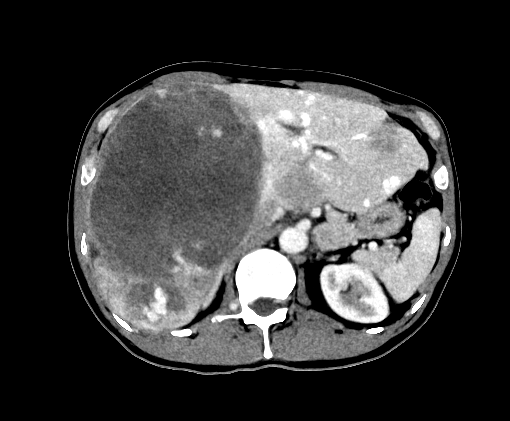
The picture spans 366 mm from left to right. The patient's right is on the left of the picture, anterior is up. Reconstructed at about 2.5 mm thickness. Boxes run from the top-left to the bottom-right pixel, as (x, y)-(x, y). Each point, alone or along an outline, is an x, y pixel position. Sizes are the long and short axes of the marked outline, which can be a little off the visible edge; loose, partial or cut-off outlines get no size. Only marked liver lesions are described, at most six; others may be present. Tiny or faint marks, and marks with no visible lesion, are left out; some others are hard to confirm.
CT of the upper abdomen, portal venous phase, axial slice, narrow liver window (level 70, width 180 HU).
This slice shows at least three marked liver lesions. (1) Large poorly enhancing, hypoattenuating lesion, in the liver, at (179, 179). (2) 32 x 31 mm round hypoattenuating lesion mainly in the left lobe, outline (301, 165) (305, 166) (308, 169) (319, 191) (317, 198) (313, 202) (303, 207) (293, 207) (277, 195) (276, 184) (281, 178). (3) Hypoattenuating lesion in the left lobe, at (387, 139). Lesion 1 is hypoattenuating to the liver parenchyma by about 45 HU (45 versus 90 HU).